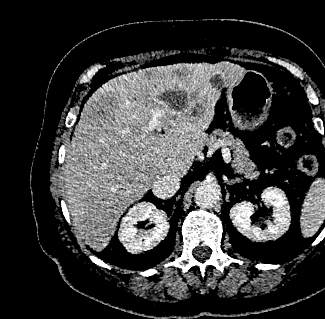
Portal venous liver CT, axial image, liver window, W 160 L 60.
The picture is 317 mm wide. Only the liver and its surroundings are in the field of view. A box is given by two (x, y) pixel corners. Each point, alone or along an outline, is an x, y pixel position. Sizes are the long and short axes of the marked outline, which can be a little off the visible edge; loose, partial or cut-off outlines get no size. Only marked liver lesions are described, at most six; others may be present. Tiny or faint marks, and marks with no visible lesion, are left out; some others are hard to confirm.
This slice shows four marked liver lesions. (1) Poorly enhancing, hypoattenuating mass lesion, in the left lobe, at (176, 98). (2) Faintly hypoattenuating lesion, mostly in the right hepatic lobe, at (99, 111). (3) 14 by 13 mm hypoattenuating focal lesion in the left hepatic lobe, within (210, 75)-(223, 87). (4) Hypoattenuating lesion, 7 mm, in the left lobe, within (147, 71)-(152, 77). Lesion 1 is hypoattenuating to the liver parenchyma by about 35 HU (45 versus 80 HU). It may consist of adjoining lesions.